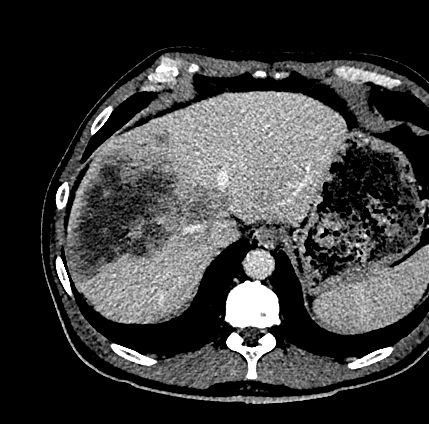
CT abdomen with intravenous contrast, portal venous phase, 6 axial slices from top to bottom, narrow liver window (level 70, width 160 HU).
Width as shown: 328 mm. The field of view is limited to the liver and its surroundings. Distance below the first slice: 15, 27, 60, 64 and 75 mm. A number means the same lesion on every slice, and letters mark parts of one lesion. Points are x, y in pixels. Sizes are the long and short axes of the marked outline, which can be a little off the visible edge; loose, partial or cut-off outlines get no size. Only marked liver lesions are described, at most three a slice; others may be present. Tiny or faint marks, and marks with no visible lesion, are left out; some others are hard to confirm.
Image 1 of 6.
This slice shows two marked liver lesions. (1) Lobulated hypoattenuating lesion, 132 x 84 mm overall, mostly in the right hepatic lobe, at (132, 206). (2) Hypoattenuating focal lesion, 10 x 9 mm, in the liver, at (160, 139). Lesion 1 is hypoattenuating to the liver parenchyma by about 55 HU (35 versus 90 HU). It enhances only in part, measuring from about 5 to 80 HU.
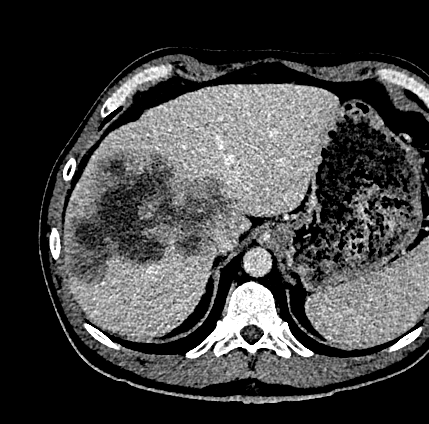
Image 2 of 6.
(1) This slice shows a lobulated hypoattenuating mass lesion mostly in the right hepatic lobe, about 140 x 88 mm overall. It is hypoattenuating to the liver parenchyma by about 45 HU (45 versus 90 HU). It is partially enhancing, ranging from about 10 to 80 HU.
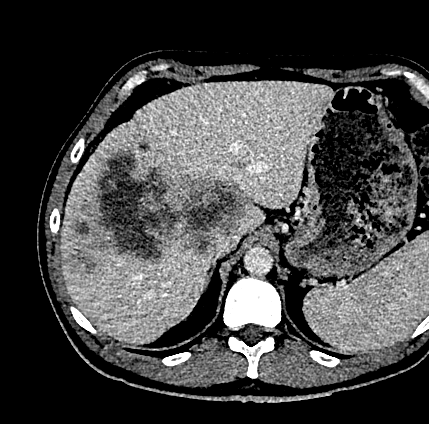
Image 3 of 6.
This slice shows three marked areas, which belong to two liver lesions. (1a) Lobulated hypoattenuating part, 134 x 84 mm overall, in the liver, at (137, 213). (1b) Hypoattenuating part, in the right liver lobe, at (79, 260). (3) Hypoattenuating lesion, 8 x 6 mm, in the liver, at (143, 146). Lesion 3 is too small to characterize. Part 1a is hypoattenuating to the liver parenchyma by about 45 HU (45 versus 90 HU). It enhances only in part, measuring from about 10 to 80 HU.
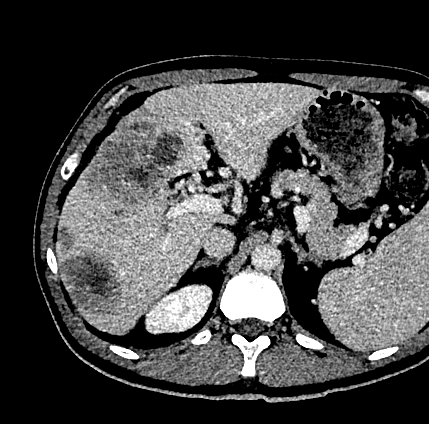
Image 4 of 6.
Three marked liver lesions are seen on this slice. (1) 80 x 62 mm poorly enhancing, hypoattenuating lesion mainly in the right lobe, at (131, 164). (4) 52 x 41 mm poorly enhancing, hypoattenuating lesion in the right liver lobe, toward the back, at (93, 282). (5) 17 x 11 mm hypoattenuating, poorly enhancing lesion in the right hepatic lobe, subcapsular, at (66, 240). Lesion 1 measures about 60 HU against about 90 HU in the liver around it.
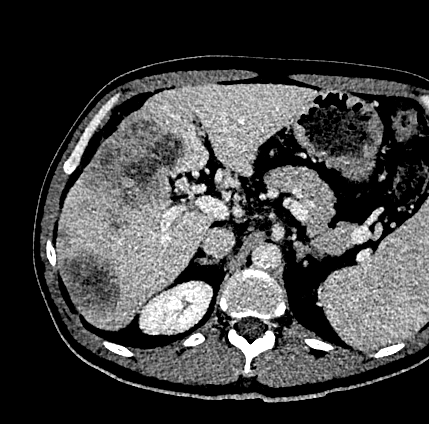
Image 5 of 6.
There are four marked areas on this slice; they are parts of three liver lesions. (1a) 81 x 62 mm hypoattenuating, poorly enhancing part mostly in the right hepatic lobe, at (130, 166). (4) Oval poorly enhancing, hypoattenuating mass lesion, 55 x 41 mm, in the right liver lobe, toward the back, subcapsular, at (93, 283). (1b) Hypoattenuating part in the right hepatic lobe, at (116, 223). Part 1a measures about 60 HU against about 90 HU in the liver around it.
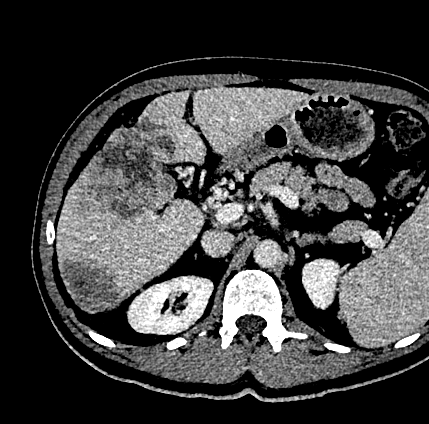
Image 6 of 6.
Two focal liver lesions are marked on this slice. (1) Poorly enhancing, hypoattenuating mass lesion, 87 x 63 mm, mostly in the right hepatic lobe, abutting the liver capsule, at (126, 177). (4) 50 x 34 mm ovoid poorly enhancing, hypoattenuating lesion in the right hepatic lobe, posteriorly, subcapsular, at (92, 287). Lesion 1 is hypoattenuating to the liver parenchyma by about 35 HU (55 versus 90 HU).
Summary: The scan holds five marked liver lesions.